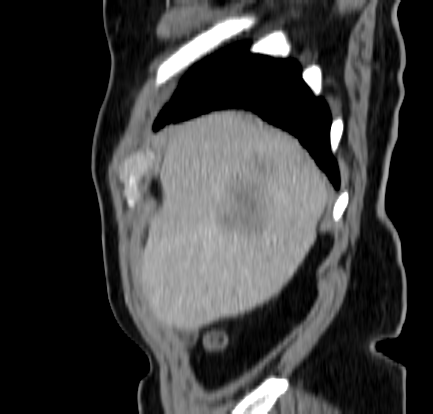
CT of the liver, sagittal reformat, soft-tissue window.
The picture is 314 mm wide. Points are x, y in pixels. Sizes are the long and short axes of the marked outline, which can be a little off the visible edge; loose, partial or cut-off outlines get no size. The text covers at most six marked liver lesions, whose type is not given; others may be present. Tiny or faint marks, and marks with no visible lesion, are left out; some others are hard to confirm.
FINDINGS: There is a hypoattenuating lesion in the right liver lobe, measuring about 64 x 39 mm. It is hypoattenuating to the liver parenchyma by about 30 HU (65 versus 95 HU).
Summary: Hypoattenuating lesion in the right liver lobe, up to 6.4 cm here.